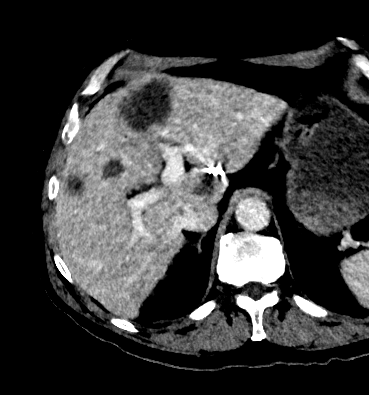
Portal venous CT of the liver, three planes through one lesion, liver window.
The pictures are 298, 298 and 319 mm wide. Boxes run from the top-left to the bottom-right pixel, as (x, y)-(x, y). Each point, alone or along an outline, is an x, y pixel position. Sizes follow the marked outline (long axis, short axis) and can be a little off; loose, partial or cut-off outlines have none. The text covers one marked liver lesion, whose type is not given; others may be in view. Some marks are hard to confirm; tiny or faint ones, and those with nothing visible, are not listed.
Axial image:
This slice shows a hypoattenuating lesion in the liver, about 48 x 40 mm. It measures about 20 HU against about 80 HU in the liver around it. Its bounding box is (118, 79)-(171, 131).
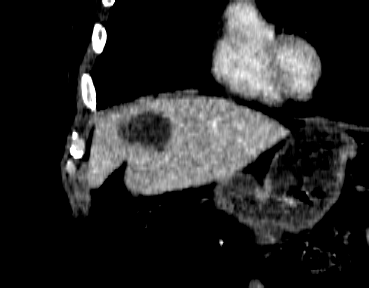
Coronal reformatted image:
44 x 34 mm. It lies within (118, 111)-(171, 150).
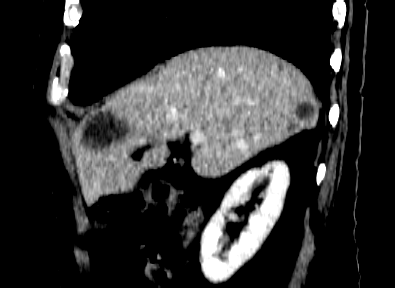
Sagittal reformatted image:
41 x 34 mm. It lies within (82, 111)-(130, 150).
IMPRESSION: The lesion has a longest axial diameter of 48 mm over all slices, spans 35 mm from top to bottom and holds about 32 mL.